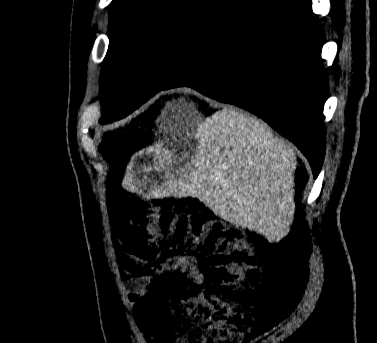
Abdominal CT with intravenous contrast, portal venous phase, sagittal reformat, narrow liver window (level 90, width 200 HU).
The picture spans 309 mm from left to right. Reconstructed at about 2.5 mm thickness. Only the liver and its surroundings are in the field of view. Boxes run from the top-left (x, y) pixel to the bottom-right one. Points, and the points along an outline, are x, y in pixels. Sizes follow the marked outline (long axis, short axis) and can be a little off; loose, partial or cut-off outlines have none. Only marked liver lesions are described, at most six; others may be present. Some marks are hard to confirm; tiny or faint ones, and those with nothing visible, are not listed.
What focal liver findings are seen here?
There is a lobulated poorly enhancing, hypoattenuating mass in the right lobe, measuring about 8.7 x 4.0 cm overall.
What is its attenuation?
It measures about 55 HU against about 105 HU in the liver around it. It could be a cluster of lesions or two adjacent lesions that have merged.
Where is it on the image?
Its edge follows 172,102 192,105 200,119 195,133 198,141 195,153 185,171 175,170 168,174 163,187 146,194 127,188 125,180 128,168 136,155 151,151 167,161 171,159 171,154 162,147 159,122 164,108.